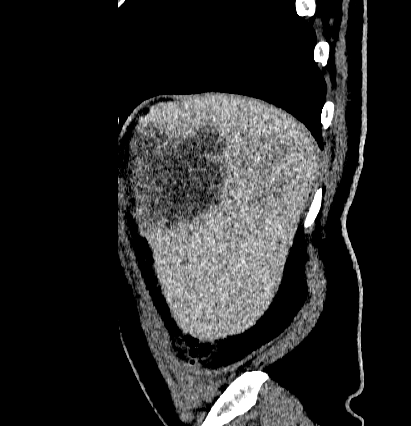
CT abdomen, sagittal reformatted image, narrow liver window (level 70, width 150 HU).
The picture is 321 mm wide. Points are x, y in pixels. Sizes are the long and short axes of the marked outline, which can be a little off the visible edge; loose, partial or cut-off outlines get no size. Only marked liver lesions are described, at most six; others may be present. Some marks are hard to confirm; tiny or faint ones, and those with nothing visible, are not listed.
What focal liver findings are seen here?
A large hypoattenuating lesion is seen in the right liver lobe.
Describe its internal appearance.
It is hypoattenuating to the liver parenchyma by about 40 HU (40 versus 80 HU). It is heterogeneous, ranging from about 20 to 85 HU. Its outline is notched, as when neighboring lesions touch.
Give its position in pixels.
Position: (189, 184).